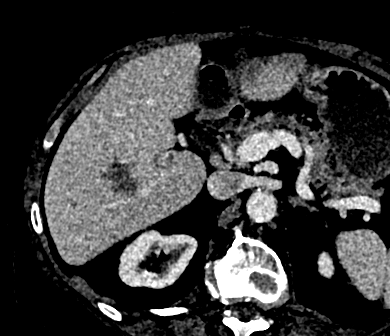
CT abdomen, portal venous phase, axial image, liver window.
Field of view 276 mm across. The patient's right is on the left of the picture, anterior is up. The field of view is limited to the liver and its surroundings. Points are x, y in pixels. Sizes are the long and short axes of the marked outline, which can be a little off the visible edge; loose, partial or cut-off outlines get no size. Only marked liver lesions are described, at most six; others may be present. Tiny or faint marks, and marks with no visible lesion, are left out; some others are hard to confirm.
On this image: There is a poorly enhancing, hypoattenuating lesion in the right liver lobe. This slice passes near its upper end. It measures about 60 HU against about 110 HU in the liver around it. Position: (120, 176).
Summary: Poorly enhancing, hypoattenuating lesion in the right liver lobe.